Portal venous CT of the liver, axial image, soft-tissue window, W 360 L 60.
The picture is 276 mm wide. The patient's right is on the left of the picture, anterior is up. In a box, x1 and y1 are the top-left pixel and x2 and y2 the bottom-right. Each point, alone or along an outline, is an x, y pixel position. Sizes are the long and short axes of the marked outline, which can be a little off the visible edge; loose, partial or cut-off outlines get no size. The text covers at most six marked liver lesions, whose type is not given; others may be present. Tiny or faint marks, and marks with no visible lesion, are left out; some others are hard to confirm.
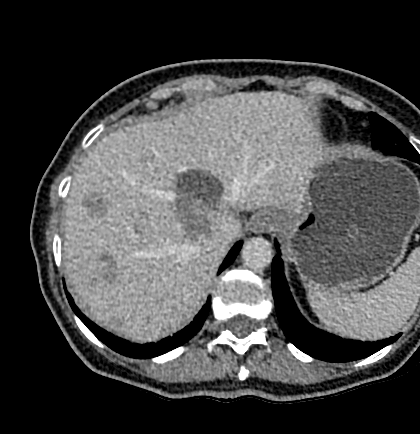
FINDINGS: Three focal liver lesions are marked on this slice. (1) Ovoid hypoattenuating lesion, 47 x 31 mm, in the liver, outline 191,170 200,170 209,173 220,182 222,188 218,203 213,212 213,223 210,231 193,241 187,238 183,225 176,217 172,208 177,196 177,176. (2) 19 x 15 mm hypoattenuating lesion in the right hepatic lobe, outline 102,255 111,256 119,267 119,272 112,281 105,281 101,279 98,274 100,268 100,257. (3) 16 x 14 mm hypoattenuating, poorly enhancing lesion in the right hepatic lobe, outline 92,194 102,196 106,202 105,211 101,215 92,215 83,204 84,199. Lesion 1 measures about 40 HU against about 105 HU in the liver around it. It is partially enhancing, ranging from about -5 to 75 HU. It is well defined.
IMPRESSION: Multiple liver lesions, up to 4.7 cm here. All are hypoattenuating to the liver.